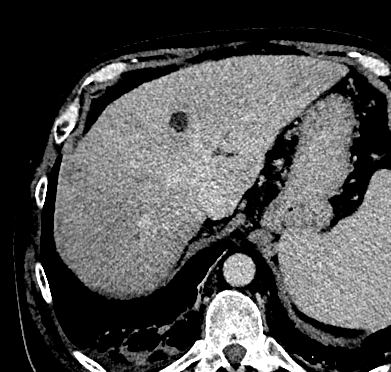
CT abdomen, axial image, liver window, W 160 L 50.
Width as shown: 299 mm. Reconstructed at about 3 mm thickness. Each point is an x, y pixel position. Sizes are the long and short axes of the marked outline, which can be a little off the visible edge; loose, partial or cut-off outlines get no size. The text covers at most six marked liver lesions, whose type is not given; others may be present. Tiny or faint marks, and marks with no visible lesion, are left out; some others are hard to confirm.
Two marked liver lesions are seen on this slice. (1) Mildly hypoattenuating focal lesion, in the right lobe, at (73, 171). It is larger on the slices below. (2) 16 by 15 mm round hypoattenuating lesion in the left hepatic lobe, at (179, 122). Lesion 1 measures about 45 HU against about 60 HU in the liver around it.